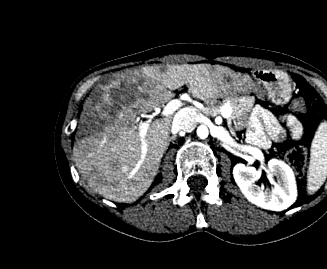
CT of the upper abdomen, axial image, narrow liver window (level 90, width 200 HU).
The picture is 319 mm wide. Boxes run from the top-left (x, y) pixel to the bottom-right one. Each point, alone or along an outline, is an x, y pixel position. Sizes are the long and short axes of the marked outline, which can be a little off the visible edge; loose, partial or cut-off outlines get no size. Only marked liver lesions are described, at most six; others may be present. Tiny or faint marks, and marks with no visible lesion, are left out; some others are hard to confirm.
FINDINGS: There are five marked areas on this slice; they are parts of four liver lesions. (1a) Large lobulated hypoattenuating part mostly in the right hepatic lobe, at (102, 118). (1b) Lobulated hypoattenuating part, in the right liver lobe, posteriorly, at (110, 183). (2) Hypoattenuating focal lesion, in the right hepatic lobe, at (115, 164). (3) 8 mm hypoattenuating focal lesion in the liver, within (159, 66) to (166, 73). (4) 8 mm hypoattenuating lesion in the left hepatic lobe, within (224, 75) to (231, 82). At this size, lesion 3 is too small to characterize. Part 1a is hypoattenuating to the liver parenchyma by about 35 HU (70 versus 105 HU). It could be a cluster of lesions or two adjacent lesions that have merged.
Impression: Multiple liver lesions in both lobes. All are hypoattenuating to the liver.